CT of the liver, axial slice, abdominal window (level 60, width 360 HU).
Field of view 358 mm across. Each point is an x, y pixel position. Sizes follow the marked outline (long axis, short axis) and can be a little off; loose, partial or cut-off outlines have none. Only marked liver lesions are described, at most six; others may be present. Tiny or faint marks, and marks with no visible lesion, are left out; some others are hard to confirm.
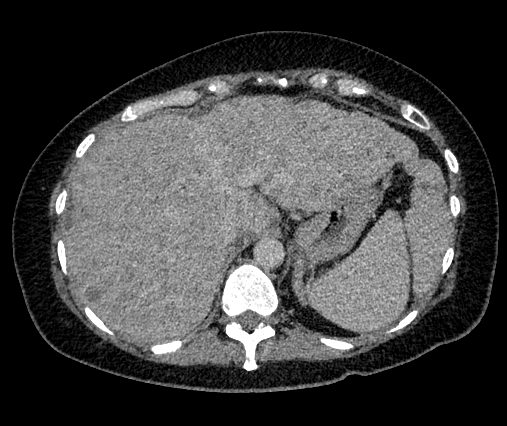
FINDINGS: This slice shows at least two marked liver lesions. (1) Hypoattenuating focal lesion, 1.2 x 1.1 cm, in the right hepatic lobe, posteriorly, at (93, 294). (2) 0.7 x 0.5 cm hypoattenuating focal lesion in the left lobe, at (389, 155). At this size, lesion 2 is too small to characterize. Lesion 1's attenuation is about 35 HU; the adjacent liver is about 75 HU.
IMPRESSION: Multiple liver lesions in both lobes, up to 1.2 cm here.